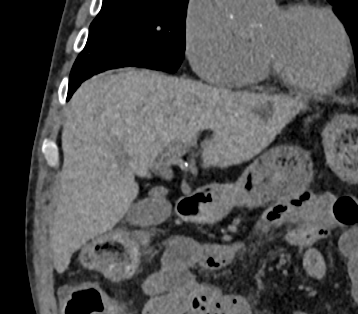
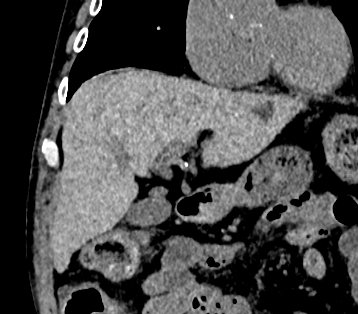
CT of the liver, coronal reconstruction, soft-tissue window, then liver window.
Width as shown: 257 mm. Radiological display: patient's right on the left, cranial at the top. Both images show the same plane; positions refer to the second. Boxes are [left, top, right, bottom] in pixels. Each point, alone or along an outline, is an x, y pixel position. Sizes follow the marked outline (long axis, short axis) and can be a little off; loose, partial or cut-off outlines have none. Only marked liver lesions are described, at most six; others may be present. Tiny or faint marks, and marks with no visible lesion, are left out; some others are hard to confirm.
- Findings: This plane shows a hypoattenuating focal lesion in the left hepatic lobe, about 1.7 x 1.4 cm.
- Appearance: Its attenuation is about 10 HU; the adjacent liver is about 60 HU.
- Position: [252, 100, 274, 120].
- Impression: Hypoattenuating focal lesion in the left hepatic lobe, 1.7 cm on this plane.